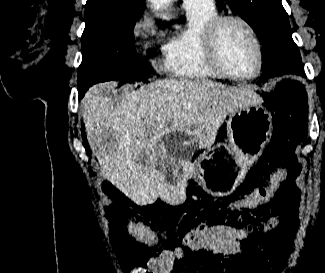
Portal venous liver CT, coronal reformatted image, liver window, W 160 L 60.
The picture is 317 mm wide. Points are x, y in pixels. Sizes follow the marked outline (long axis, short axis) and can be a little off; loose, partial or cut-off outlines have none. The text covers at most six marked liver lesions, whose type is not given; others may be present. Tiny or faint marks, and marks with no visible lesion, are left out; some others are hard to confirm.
Findings: At least three marked liver lesions are seen on this plane. (1) Hypoattenuating, poorly enhancing lesion, 69 by 44 mm overall, mostly in the left hepatic lobe, at (173, 150). (2) 31 by 27 mm hypoattenuating lesion mostly in the right hepatic lobe, at (105, 141). (3) Hypoattenuating lesion in the liver, at (108, 93). Only its margin lies in this plane. Lesion 1's attenuation is about 45 HU; the adjacent liver is about 80 HU. Its outline is notched, as when neighboring lesions touch.
IMPRESSION: Multiple liver lesions in both lobes, up to 6.9 cm here. All are hypoattenuating to the liver.